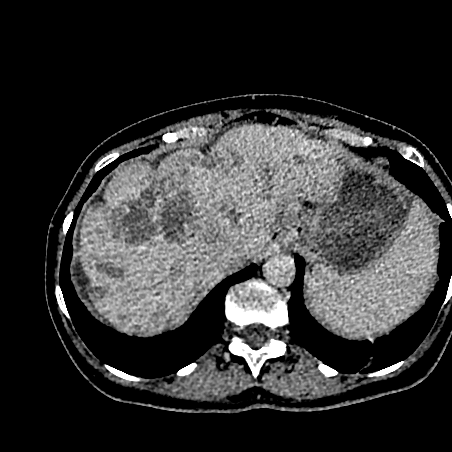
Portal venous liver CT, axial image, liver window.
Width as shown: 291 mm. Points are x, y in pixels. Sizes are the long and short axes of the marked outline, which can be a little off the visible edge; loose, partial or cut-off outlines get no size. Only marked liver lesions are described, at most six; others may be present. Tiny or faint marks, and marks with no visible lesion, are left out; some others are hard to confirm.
Findings: There are at least five marked areas on this slice; they are parts of at least three liver lesions. (1a) Large hypoattenuating part mainly in the right lobe, at (160, 205). (2a) Hypoattenuating part, in the left liver lobe, at (266, 172). This slice passes near its upper end. (1b) Poorly enhancing, hypoattenuating part, 1.7 x 0.7 cm, in the right lobe, at (112, 272). (3) Hypoattenuating lesion in the liver, at (230, 211). (2b) Hypoattenuating part, in the left hepatic lobe, at (297, 158). This slice passes near its upper end. Part 1a's attenuation is about 55 HU; the adjacent liver is about 90 HU. It enhances only in part, measuring from about 25 to 100 HU.
Conclusion: Multiple liver lesions in both lobes. All are hypoattenuating to the liver.